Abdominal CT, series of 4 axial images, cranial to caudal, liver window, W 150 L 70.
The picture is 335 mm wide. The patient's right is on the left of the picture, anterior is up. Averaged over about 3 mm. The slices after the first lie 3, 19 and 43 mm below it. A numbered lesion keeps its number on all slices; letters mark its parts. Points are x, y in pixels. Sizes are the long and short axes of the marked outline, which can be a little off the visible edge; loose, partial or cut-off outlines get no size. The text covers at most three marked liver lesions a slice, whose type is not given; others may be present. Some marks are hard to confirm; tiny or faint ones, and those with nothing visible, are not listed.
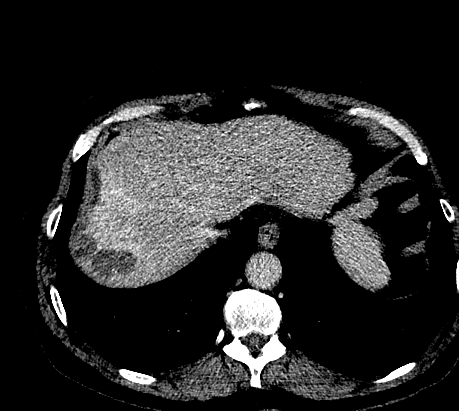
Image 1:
Two marked liver lesions are seen on this slice. (1) Lobulated hypoattenuating mass lesion in the right liver lobe, subcapsular, 5.0 x 2.2 cm overall, at (105, 263). (2) Hypoattenuating lesion, in the right hepatic lobe, at (92, 198). Lesion 1's attenuation is about 45 HU; the adjacent liver is about 80 HU. Its outline is notched, as when neighboring lesions touch.
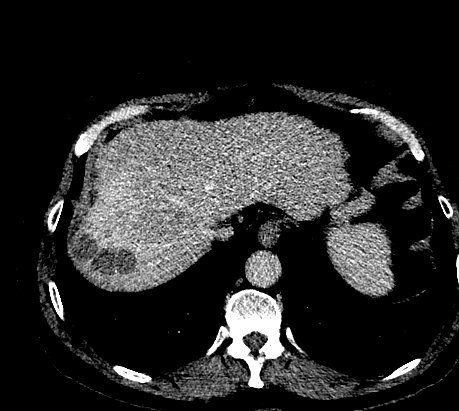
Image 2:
(1) Hypoattenuating lesion in the right liver lobe, about 5.2 x 2.1 cm overall. It measures about 40 HU against about 85 HU in the liver around it. It may consist of adjoining lesions.
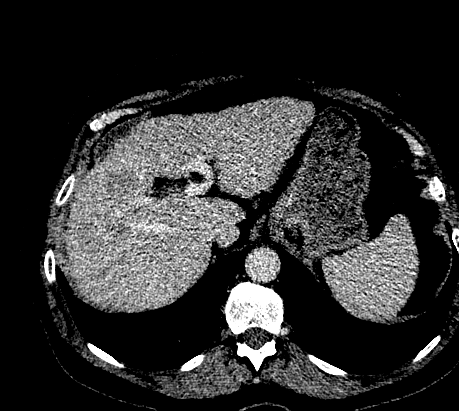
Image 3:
(3) This slice shows a hypoattenuating focal lesion in the right liver lobe, about 2.1 x 1.7 cm. Its attenuation is about 65 HU; the adjacent liver is about 85 HU. Location on the image: (119, 185).
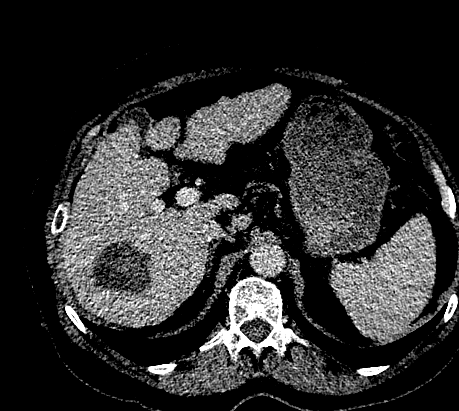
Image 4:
(4) There is a round hypoattenuating mass in the right lobe, toward the back, measuring about 4.5 x 4.2 cm. It is hypoattenuating to the liver parenchyma by about 50 HU (30 versus 80 HU).
Impression: The scan holds four marked liver lesions in the right lobe. The largest by volume has a longest axial diameter of 51 mm over all slices, spans 56 mm from top to bottom and holds about 40 mL.